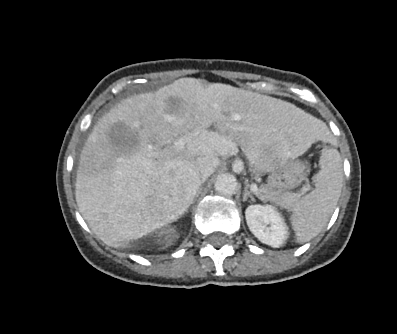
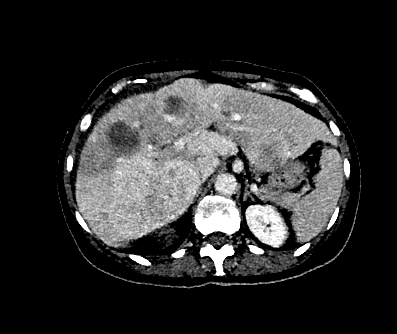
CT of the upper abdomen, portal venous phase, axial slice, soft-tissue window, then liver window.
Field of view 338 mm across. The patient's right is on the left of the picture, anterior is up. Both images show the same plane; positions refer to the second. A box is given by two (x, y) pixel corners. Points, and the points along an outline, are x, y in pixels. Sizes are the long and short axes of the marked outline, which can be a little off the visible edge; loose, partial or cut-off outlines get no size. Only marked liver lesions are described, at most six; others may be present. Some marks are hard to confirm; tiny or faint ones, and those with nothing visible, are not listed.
At least four marked liver lesions are seen on this slice. (1) Rounded hypoattenuating, poorly enhancing lesion, 32 by 30 mm, in the right hepatic lobe, outline (116, 122) (123, 122) (137, 132) (140, 144) (138, 149) (134, 153) (130, 155) (112, 156) (106, 147) (107, 130) (110, 125). (2) Slightly hypoattenuating focal lesion in the liver, at (269, 158). (3) 19 by 17 mm round hypoattenuating lesion in the liver, outline (170, 96) (178, 97) (183, 101) (184, 111) (182, 113) (169, 114) (165, 111) (165, 100). (4) Lesion in the right liver lobe, at (107, 165). Lesion 1's attenuation is about 55 HU; the adjacent liver is about 100 HU.